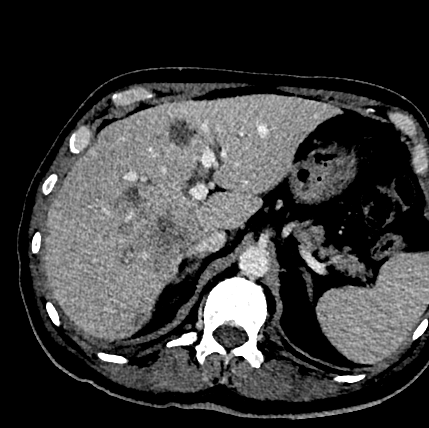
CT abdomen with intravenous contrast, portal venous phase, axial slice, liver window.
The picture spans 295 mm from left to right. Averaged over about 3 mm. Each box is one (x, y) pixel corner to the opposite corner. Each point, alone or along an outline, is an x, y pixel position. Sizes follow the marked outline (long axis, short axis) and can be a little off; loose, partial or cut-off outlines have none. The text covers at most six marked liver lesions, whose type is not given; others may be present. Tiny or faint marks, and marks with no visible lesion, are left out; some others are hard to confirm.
Findings: This slice shows at least three marked liver lesions. (1) Slightly hypoattenuating lesion mostly in the right hepatic lobe, at (171, 235). (2) 20 by 20 mm hypoattenuating, poorly enhancing lesion in the liver, within (168, 119) to (196, 146). (3) Rounded hypoattenuating, poorly enhancing lesion, 14 by 12 mm, in the right hepatic lobe, within (124, 187) to (141, 205). Lesion 1's attenuation is about 75 HU; the adjacent liver is about 90 HU.
Conclusion: Multiple liver lesions. All are hypoattenuating to the liver.